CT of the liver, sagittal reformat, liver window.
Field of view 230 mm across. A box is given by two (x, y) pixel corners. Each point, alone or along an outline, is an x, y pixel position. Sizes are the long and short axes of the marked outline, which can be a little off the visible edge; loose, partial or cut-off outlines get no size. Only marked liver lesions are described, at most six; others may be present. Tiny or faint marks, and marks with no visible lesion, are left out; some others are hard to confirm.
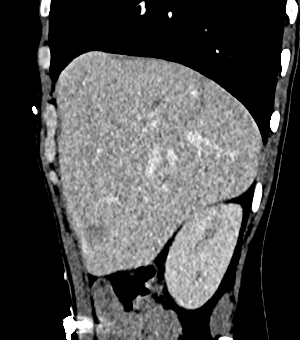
On this image: This plane shows a hypoattenuating lesion in the right lobe, anteriorly. It is hypoattenuating to the liver parenchyma by about 25 HU (75 versus 100 HU). Position: (95, 231).
Impression: Hypoattenuating lesion in the right lobe on this plane.